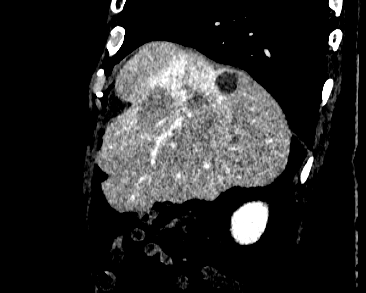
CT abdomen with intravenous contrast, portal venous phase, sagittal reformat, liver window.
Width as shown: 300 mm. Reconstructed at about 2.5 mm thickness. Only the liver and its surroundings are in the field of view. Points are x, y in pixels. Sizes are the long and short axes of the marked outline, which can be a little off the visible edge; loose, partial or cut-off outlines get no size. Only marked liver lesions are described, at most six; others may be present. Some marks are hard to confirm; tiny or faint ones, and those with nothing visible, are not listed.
This plane shows four marked liver lesions. (1) 32 by 22 mm hypoattenuating lesion in the liver, at (158, 103). (2) 20 by 19 mm poorly enhancing, hypoattenuating lesion in the liver, at (226, 81). (3) 16 by 13 mm hypoattenuating focal lesion in the liver, at (197, 100). (4) Hypoattenuating focal lesion in the liver, at (234, 139). This plane passes near its edge. Lesion 1 measures about 95 HU against about 125 HU in the liver around it.